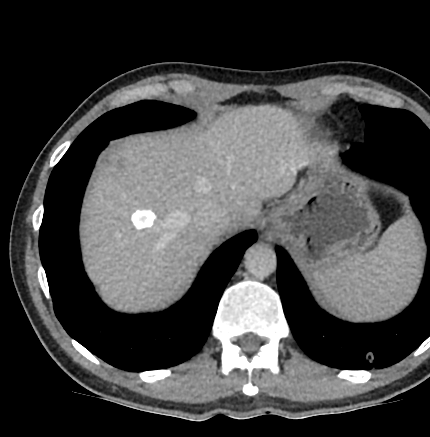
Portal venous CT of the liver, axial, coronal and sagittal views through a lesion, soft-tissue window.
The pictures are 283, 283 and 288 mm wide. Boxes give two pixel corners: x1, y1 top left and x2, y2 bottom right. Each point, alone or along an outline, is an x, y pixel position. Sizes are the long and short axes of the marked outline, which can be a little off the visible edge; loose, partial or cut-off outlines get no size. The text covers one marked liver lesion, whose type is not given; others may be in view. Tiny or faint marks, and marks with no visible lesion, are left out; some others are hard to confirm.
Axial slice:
Round markedly hyperattenuating lesion in the right hepatic lobe, about 15 by 13 mm. A markedly hyperattenuating focus of over 500 HU lies within it at (148, 222). Position: x1=133 y1=210 x2=154 y2=228.
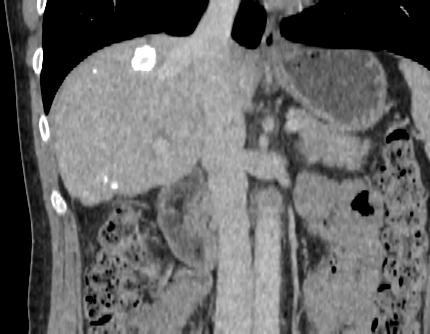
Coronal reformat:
18 by 16 mm. Its bounding box is x1=133 y1=49 x2=154 y2=72.
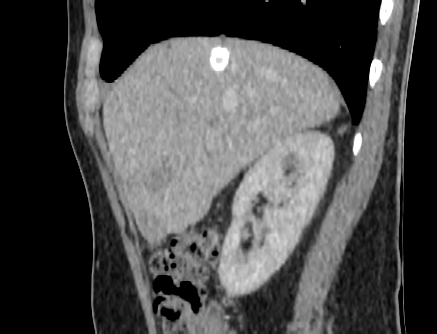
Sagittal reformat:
17 by 13 mm. Position: x1=210 y1=49 x2=228 y2=72.
Conclusion: The lesion spans 14 mm transverse, 13 mm anteroposterior and 16 mm craniocaudal, volume about 1.8 mL.